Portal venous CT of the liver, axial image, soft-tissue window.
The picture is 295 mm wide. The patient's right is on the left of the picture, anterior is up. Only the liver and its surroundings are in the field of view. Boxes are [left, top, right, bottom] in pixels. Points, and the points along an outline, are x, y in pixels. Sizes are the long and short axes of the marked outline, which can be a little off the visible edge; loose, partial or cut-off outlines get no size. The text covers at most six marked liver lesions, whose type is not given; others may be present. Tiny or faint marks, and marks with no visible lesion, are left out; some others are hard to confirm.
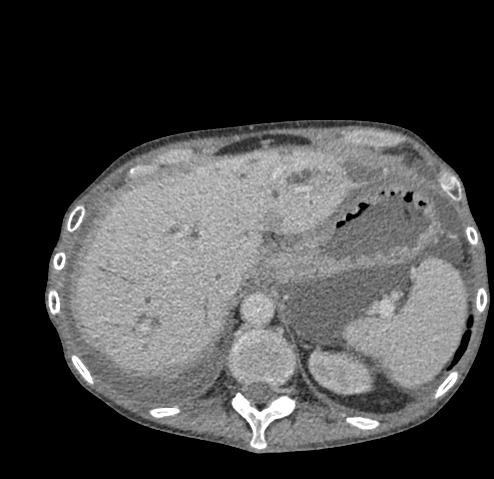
This slice shows three marked liver lesions. (1) 2.2 x 1.6 cm hypoattenuating, poorly enhancing lesion in the left lobe, within [344, 157, 379, 182]. (2) 1.4 x 1.3 cm rounded hypoattenuating lesion in the left liver lobe, within [260, 211, 282, 232]. (3) Hypoattenuating lesion, in the left liver lobe, abutting the liver capsule, at (281, 149). This slice passes near its upper end. Lesion 1 measures about 35 HU against about 80 HU in the liver around it.